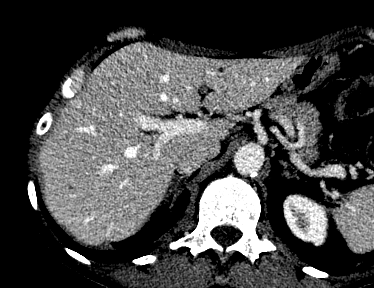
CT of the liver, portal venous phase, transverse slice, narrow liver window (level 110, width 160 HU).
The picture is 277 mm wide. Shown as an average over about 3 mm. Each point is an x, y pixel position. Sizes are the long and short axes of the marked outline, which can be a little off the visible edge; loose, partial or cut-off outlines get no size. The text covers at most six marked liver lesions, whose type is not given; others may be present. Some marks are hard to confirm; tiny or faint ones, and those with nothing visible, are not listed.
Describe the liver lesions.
Hypoattenuating lesion in the left hepatic lobe, about 5 mm. It is too small to characterize.
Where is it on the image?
It lies at (220, 69).